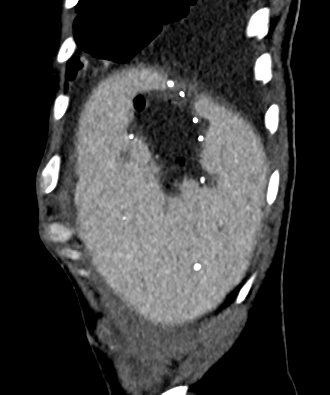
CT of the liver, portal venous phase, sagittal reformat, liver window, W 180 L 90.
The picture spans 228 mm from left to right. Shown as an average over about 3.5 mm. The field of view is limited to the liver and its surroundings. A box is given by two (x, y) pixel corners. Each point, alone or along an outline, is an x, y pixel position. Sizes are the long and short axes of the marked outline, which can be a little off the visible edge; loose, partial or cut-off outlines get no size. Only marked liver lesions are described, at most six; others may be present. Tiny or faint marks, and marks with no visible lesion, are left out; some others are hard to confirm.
Description: There is a rounded hypoattenuating lesion in the right liver lobe, measuring about 10 by 9 mm. It measures about 75 HU against about 105 HU in the liver around it. It lies within (119, 150)-(131, 162).
Impression: Rounded hypoattenuating lesion in the right liver lobe, 1.0 cm on this plane.